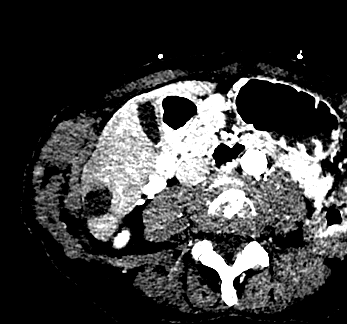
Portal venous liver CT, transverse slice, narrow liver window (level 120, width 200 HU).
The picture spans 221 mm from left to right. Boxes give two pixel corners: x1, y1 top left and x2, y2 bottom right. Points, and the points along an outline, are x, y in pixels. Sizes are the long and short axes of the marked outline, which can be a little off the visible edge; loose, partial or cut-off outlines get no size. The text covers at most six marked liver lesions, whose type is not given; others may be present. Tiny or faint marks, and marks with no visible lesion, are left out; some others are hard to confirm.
FINDINGS: There is an ovoid hypoattenuating lesion in the right hepatic lobe, measuring about 2.2 x 1.6 cm. It measures about 25 HU against about 170 HU in the liver around it. It lies within x1=85 y1=189 x2=110 y2=216.
Summary: Ovoid hypoattenuating lesion in the right hepatic lobe, 2.2 cm on this slice.